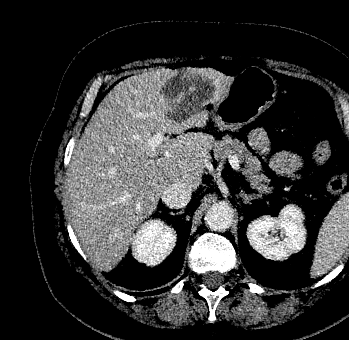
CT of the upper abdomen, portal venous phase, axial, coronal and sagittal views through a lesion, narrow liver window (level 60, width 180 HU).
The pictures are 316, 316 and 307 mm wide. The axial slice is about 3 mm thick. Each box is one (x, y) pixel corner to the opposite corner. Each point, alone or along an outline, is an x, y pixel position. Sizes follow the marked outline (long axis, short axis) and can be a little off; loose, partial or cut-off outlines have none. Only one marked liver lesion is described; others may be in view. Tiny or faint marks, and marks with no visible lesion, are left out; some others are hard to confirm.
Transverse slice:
This slice shows a hypoattenuating mass lesion in the left lobe, about 5.2 x 4.2 cm. It is hypoattenuating to the liver parenchyma by about 45 HU (30 versus 75 HU). Outline: 183,69 192,70 210,80 214,87 214,90 212,97 206,103 200,112 191,115 181,122 176,122 172,121 167,118 166,116 167,108 166,99 161,93 161,90 165,83 171,77.
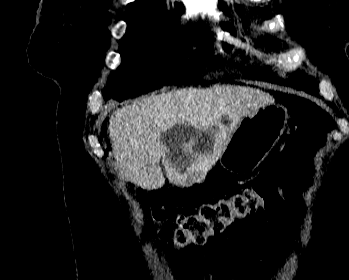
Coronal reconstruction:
5.8 x 4.3 cm. Outline: 180,122 187,122 204,129 207,129 214,125 216,125 218,127 213,134 214,142 211,154 202,157 188,172 182,174 175,172 165,162 164,157 166,152 166,147 161,142 160,139 161,133 164,130.
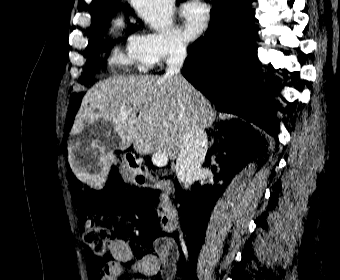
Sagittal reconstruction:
5.4 x 4.2 cm. Its outline runs through 98,118 106,119 113,125 115,131 121,139 121,146 104,161 103,165 98,173 90,174 78,172 73,166 70,159 70,146 69,145 70,137 75,130 84,123 93,122.
IMPRESSION: The lesion has a longest axial diameter of 54 mm over all slices, spans 51 mm from top to bottom and holds about 50 mL.